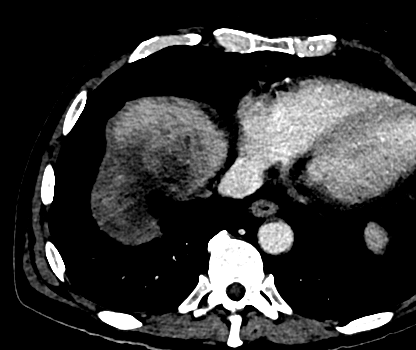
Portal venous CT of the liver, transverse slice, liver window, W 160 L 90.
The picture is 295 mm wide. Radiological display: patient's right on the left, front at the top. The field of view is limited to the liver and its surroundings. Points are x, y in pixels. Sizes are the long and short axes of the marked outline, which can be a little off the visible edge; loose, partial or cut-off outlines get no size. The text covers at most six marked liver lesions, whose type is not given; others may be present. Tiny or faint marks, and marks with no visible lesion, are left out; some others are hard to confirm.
This slice shows a large hypoattenuating mass in the liver. It is hypoattenuating to the liver parenchyma by about 45 HU (45 versus 90 HU). It is partially enhancing, ranging from about 15 to 80 HU. It may consist of adjoining lesions. It lies at (161, 158).